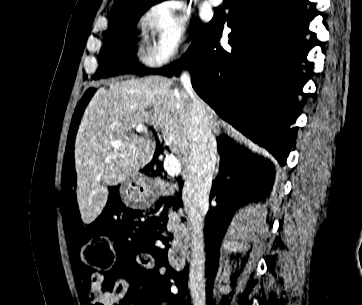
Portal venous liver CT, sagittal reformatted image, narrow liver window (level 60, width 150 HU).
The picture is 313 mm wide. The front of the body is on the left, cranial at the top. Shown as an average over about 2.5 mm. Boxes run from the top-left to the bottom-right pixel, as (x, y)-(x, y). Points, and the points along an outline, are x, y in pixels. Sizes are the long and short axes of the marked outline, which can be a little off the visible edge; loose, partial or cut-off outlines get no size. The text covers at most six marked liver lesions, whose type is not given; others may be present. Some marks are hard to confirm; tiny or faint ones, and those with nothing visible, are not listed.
Two marked liver lesions are seen on this plane. (1) Hypoattenuating, poorly enhancing focal lesion, in the liver, at (178, 87). (2) Hypoattenuating lesion, 0.6 x 0.4 cm, in the left liver lobe, within (104, 87)-(110, 90). At this size, lesion 2 is too small to characterize. Lesion 1 is hypoattenuating to the liver parenchyma by about 40 HU (50 versus 90 HU).